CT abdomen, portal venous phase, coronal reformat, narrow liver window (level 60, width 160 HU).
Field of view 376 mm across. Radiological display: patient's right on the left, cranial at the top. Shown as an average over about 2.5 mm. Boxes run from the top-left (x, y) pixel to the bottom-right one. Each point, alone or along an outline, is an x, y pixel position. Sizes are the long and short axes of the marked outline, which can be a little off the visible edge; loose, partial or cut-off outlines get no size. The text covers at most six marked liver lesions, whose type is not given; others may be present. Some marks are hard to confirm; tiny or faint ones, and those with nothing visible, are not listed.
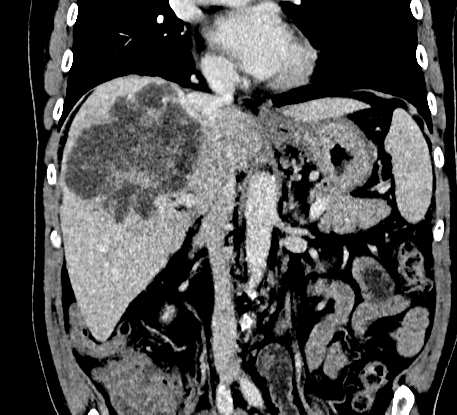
This plane shows a hypoattenuating, poorly enhancing mass lesion in the right hepatic lobe, about 12.2 x 9.9 cm. It measures about 35 HU against about 85 HU in the liver around it. Outline: 149,83 172,86 175,91 172,100 199,124 200,145 183,189 157,196 149,218 144,219 130,209 117,222 113,213 102,207 100,197 83,198 68,188 67,154 84,129 110,117 116,101 126,96 134,99.